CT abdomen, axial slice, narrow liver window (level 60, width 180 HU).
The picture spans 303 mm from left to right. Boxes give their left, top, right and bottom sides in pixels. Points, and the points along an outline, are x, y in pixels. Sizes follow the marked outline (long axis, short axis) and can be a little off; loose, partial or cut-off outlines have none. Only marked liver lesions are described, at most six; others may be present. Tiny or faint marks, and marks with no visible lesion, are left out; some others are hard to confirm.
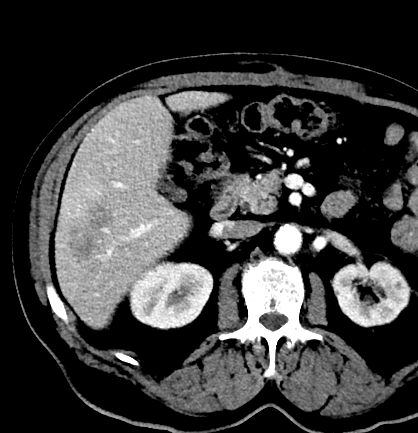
{"findings": "This slice shows a lobulated hypoattenuating mass in the right liver lobe.", "appearance": "It is hypoattenuating to the liver parenchyma by about 20 HU (75 versus 95 HU). It could be a cluster of lesions or two adjacent lesions that have merged.", "position": "(87, 241).", "impression": "Lobulated hypoattenuating mass in the right liver lobe."}